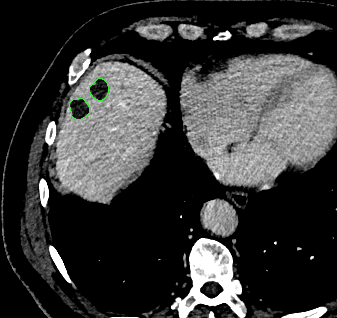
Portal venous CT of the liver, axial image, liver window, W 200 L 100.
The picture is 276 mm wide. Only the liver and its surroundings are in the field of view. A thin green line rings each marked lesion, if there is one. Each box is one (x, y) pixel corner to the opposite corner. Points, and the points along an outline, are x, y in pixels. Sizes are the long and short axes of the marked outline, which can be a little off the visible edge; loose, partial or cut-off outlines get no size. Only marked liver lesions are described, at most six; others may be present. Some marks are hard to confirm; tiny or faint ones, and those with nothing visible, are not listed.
- Findings: Two focal liver lesions are marked on this slice. (1) Rounded hypoattenuating lesion, 17 by 16 mm, in the right hepatic lobe, anteriorly, at (79, 108). (2) Hypoattenuating focal lesion, 17 by 15 mm, in the liver, at (99, 90).
- Appearance: Lesion 1 is hypoattenuating to the liver parenchyma by about 110 HU (15 versus 125 HU). Its margin is well defined.
- Impression: Two liver lesions, the largest 1.7 cm on this slice.